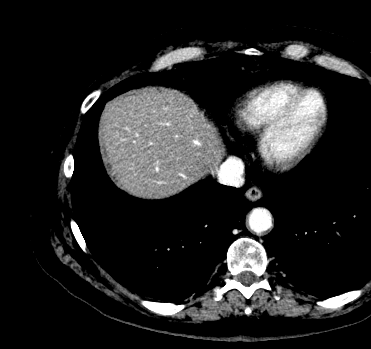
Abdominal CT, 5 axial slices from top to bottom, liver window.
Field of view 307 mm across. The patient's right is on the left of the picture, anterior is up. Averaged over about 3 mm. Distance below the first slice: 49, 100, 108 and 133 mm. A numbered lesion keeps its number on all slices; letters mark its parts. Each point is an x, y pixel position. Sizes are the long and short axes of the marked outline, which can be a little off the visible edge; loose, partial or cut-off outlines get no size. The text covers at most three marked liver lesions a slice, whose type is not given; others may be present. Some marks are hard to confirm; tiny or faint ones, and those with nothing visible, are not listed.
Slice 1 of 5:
No marked lesion here. The liver measures about 75 HU.
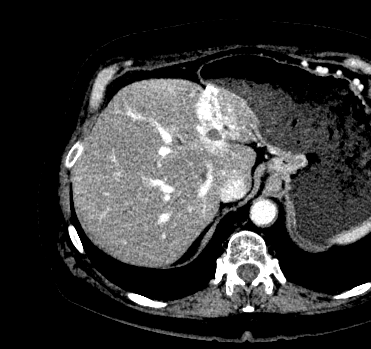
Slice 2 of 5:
(1) A hypoattenuating lesion is seen in the liver; it measures about 10 by 9 mm on this slice. Position: (213, 134).
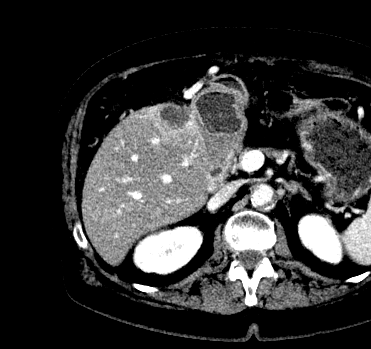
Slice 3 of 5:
(2) This slice shows a hypoattenuating lesion in the liver, about 25 by 20 mm. Its attenuation is about 35 HU; the adjacent liver is about 95 HU.
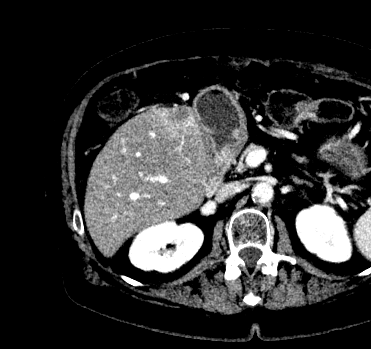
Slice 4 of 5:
(2) A hypoattenuating lesion is seen in the liver; it measures about 15 by 11 mm on this slice. Its attenuation is about 60 HU; the adjacent liver is about 95 HU.
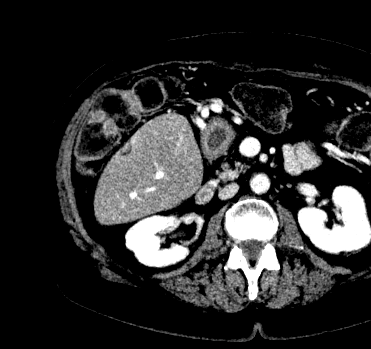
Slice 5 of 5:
(3) A hypoattenuating lesion is seen in the right hepatic lobe. It lies at (127, 150).
Impression: These slices show three marked liver lesions.